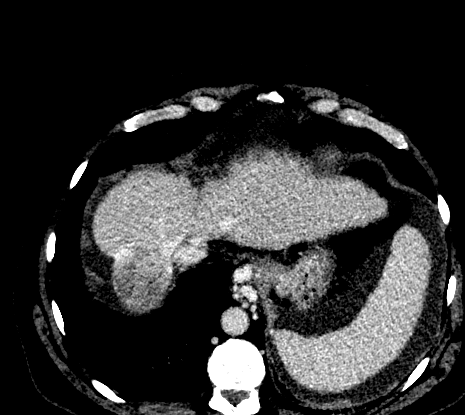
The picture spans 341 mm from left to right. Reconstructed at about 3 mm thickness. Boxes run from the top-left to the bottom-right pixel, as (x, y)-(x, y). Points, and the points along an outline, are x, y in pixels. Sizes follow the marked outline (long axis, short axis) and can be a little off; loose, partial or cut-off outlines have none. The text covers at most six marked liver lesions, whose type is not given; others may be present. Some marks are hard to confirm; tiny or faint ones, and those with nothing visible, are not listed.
Abdominal CT with intravenous contrast, portal venous phase, axial image, liver window, W 160 L 80.
Hypoattenuating mass lesion mainly in the right lobe, about 4.7 x 3.9 cm. Its attenuation is about 80 HU; the adjacent liver is about 115 HU. It lies within (112, 249)-(164, 310).